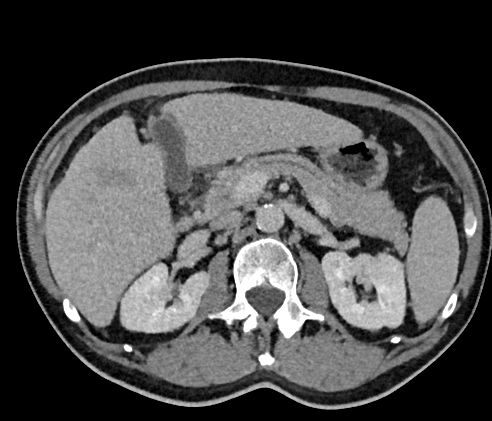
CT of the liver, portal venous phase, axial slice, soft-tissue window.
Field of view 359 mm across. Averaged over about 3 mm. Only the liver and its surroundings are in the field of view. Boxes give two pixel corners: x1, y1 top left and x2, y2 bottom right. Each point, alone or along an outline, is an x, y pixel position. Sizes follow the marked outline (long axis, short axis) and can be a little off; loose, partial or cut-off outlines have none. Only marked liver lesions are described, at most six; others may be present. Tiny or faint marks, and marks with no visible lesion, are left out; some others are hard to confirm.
FINDINGS: This slice shows a hypoattenuating focal lesion in the right liver lobe. This slice passes near its lower end. It measures about 70 HU against about 95 HU in the liver around it. Location on the image: (121, 178).
Conclusion: Hypoattenuating focal lesion in the right liver lobe.